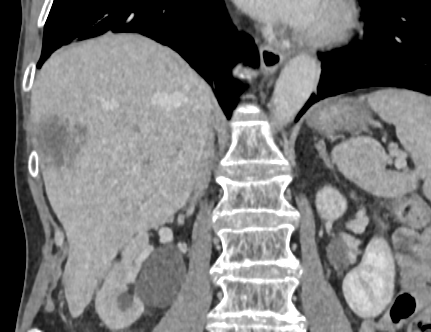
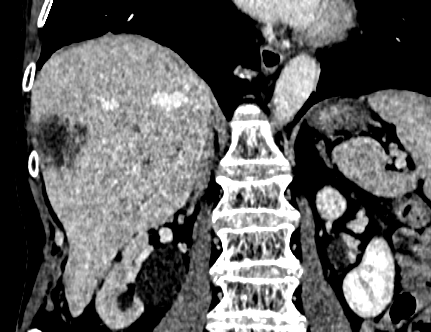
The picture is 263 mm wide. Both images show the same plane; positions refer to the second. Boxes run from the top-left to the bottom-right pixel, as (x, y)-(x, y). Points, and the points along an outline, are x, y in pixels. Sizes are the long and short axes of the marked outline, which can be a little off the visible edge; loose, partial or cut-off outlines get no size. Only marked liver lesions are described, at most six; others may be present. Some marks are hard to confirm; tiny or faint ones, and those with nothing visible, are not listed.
CT of the upper abdomen, portal venous phase, coronal reformatted image, shown in an abdominal window and a narrow liver window.
Description: Hypoattenuating mass in the right hepatic lobe, about 3.4 x 3.3 cm. It measures about 40 HU against about 100 HU in the liver around it. It enhances only in part, measuring from about 15 to 75 HU. Position: (33, 115)-(86, 167).
Conclusion: Hypoattenuating mass, 3.4 cm, in the right hepatic lobe.